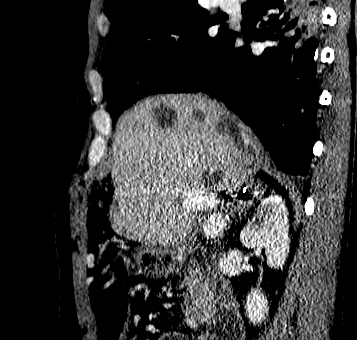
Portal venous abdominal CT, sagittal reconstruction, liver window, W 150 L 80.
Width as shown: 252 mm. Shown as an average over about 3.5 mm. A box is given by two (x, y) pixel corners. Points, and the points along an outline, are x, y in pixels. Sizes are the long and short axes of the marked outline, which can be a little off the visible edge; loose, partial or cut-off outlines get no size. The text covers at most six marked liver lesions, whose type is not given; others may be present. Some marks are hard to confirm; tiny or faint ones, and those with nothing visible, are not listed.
FINDINGS: Four focal liver lesions are marked on this plane. (1) 2.5 x 1.5 cm oval hypoattenuating, poorly enhancing focal lesion in the liver, subcapsular, within (217, 115)-(242, 145). (2) Hypoattenuating, poorly enhancing lesion, 1.9 x 1.7 cm, in the liver, within (152, 104)-(176, 128). (3) Round poorly enhancing, hypoattenuating lesion, 1.5 x 1.3 cm, in the liver, within (202, 170)-(221, 188). (4) Hypoattenuating lesion, 0.9 x 0.7 cm, in the liver, within (193, 111)-(204, 120). Lesion 4 is too small to characterize. Lesion 1's attenuation is about 40 HU; the adjacent liver is about 80 HU.
Impression: Multiple liver lesions, up to 2.5 cm here. All are hypoattenuating to the liver.